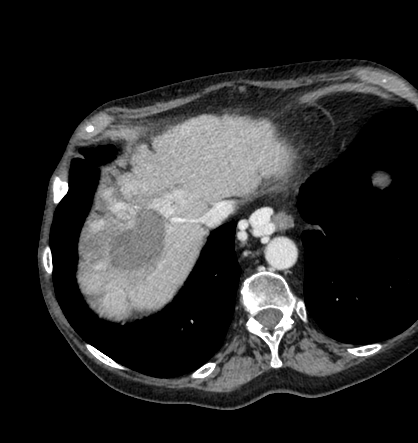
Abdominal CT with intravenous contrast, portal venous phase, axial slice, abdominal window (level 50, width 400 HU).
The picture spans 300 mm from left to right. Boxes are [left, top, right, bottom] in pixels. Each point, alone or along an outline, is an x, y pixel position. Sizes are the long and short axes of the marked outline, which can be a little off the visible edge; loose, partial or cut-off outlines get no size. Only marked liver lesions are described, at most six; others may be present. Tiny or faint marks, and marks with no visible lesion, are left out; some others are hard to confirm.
Findings: A large hypoattenuating, poorly enhancing mass lesion is seen in the right liver lobe. It is hypoattenuating to the liver parenchyma by about 60 HU (55 versus 115 HU). It lies at (140, 246).
IMPRESSION: Large hypoattenuating, poorly enhancing mass lesion in the right liver lobe.